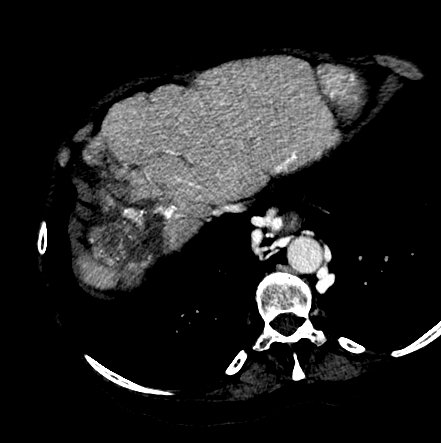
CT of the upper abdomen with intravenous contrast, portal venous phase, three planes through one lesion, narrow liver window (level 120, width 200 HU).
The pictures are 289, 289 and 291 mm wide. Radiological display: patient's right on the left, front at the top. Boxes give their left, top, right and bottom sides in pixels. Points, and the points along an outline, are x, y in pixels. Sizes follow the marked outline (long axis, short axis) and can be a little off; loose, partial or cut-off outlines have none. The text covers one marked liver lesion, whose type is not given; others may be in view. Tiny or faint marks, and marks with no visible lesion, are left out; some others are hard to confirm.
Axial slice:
There is a hypoattenuating mass in the right liver lobe. Its attenuation is about 75 HU; the adjacent liver is about 115 HU. It shows heterogeneous contrast enhancement, from about 40 to 115 HU. It lies at (117, 242).
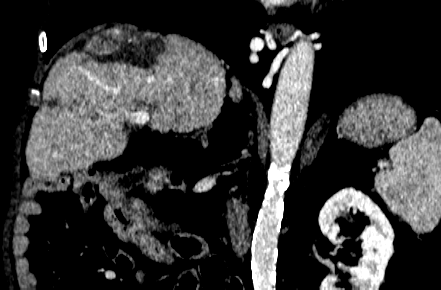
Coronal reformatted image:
It lies at (122, 48).
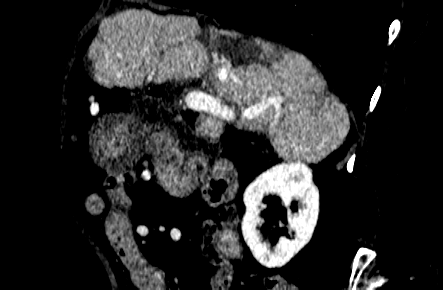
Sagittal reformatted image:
Location on the image: (241, 49).
IMPRESSION: Hypoattenuating mass in the right liver lobe.